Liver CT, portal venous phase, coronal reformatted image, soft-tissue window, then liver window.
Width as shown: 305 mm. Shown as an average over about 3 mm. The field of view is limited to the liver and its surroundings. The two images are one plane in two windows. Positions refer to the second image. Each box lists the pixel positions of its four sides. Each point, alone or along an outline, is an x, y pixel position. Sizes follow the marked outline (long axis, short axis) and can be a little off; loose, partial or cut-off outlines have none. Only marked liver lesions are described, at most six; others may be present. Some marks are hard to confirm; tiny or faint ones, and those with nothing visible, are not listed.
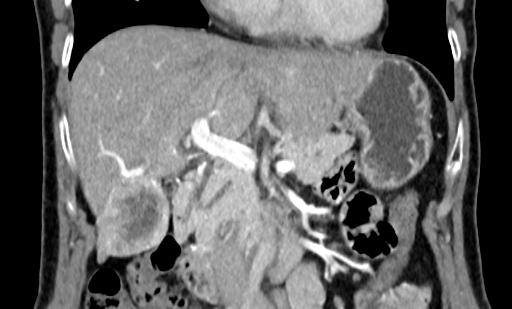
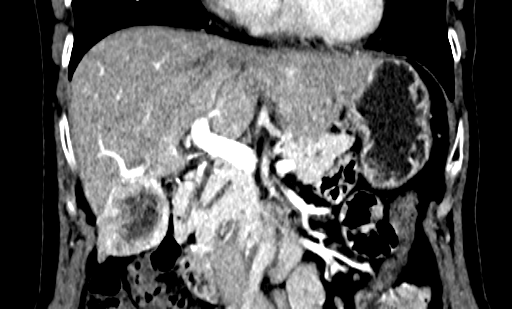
Lesion with heterogeneous contrast enhancement in the right hepatic lobe. It enhances only in part, measuring from about 35 to 140 HU. Position: (135, 218).